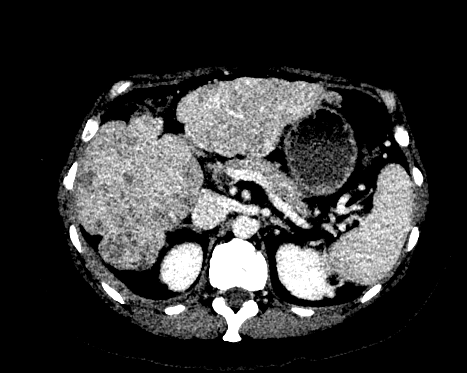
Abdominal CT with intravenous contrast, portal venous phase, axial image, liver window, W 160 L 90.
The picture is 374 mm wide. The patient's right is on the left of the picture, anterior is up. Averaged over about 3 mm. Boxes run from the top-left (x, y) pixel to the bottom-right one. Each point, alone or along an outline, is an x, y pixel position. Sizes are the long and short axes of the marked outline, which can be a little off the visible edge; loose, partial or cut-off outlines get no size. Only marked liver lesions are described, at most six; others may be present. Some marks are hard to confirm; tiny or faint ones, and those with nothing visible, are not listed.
This slice shows at least four marked areas, which belong to at least three liver lesions. (1a) Part, in the right liver lobe, at (104, 200). It is larger on the slices above. (1b) Hypoattenuating part, in the right lobe, at (114, 248). This slice passes near its lower end. (2) Hypoattenuating lesion in the right hepatic lobe, at (161, 215). (3) Hypoattenuating lesion, 0.9 cm, in the right lobe, within (124, 173) to (133, 183). At this size, lesion 3 is too small to characterize.